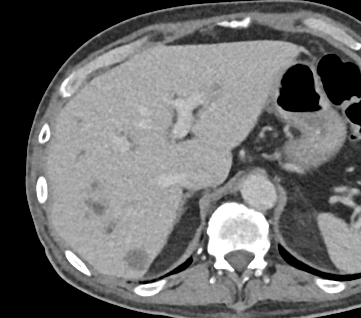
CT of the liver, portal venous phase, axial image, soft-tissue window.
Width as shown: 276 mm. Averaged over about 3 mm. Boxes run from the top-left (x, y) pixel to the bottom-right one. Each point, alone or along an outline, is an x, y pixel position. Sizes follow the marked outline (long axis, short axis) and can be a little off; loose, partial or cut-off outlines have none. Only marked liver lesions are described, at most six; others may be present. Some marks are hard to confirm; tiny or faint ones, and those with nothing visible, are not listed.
{"findings": "Five marked liver lesions are seen on this slice. (1) Rounded hypoattenuating focal lesion, 20 x 17 mm, in the right liver lobe, posteriorly, outline 133,249 142,249 147,254 147,262 143,269 133,269 128,267 125,263 123,259 124,256 128,251. (2) Hypoattenuating lesion, 16 x 10 mm, in the right liver lobe, outline 89,200 93,202 103,203 105,206 104,212 102,214 96,214 87,204 87,201. (3) Ovoid hypoattenuating lesion, 10 x 6 mm, in the right lobe, toward the back, outline 111,222 113,222 115,226 113,230 108,233 105,231 105,229. (4) Hypoattenuating lesion in the right liver lobe, at (94, 185). This slice passes near its upper end. (5) Hypoattenuating focal lesion, in the right liver lobe, at (82, 152).", "appearance": "Lesion 1 is hypoattenuating to the liver parenchyma by about 65 HU (40 versus 105 HU). Its margin is well defined.", "impression": "Multiple liver lesions in the right lobe, up to 2.0 cm here. All are hypoattenuating to the liver."}